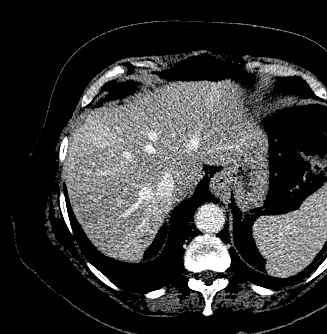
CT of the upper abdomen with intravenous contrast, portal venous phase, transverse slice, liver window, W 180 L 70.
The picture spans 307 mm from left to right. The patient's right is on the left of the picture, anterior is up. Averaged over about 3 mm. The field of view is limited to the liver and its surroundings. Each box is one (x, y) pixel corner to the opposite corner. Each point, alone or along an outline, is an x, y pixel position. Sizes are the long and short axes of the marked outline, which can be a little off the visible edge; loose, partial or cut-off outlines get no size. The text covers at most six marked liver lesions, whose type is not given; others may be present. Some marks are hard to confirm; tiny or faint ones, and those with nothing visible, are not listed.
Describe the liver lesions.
A hypoattenuating lesion is seen in the right liver lobe, toward the back. It is larger on the slices below.
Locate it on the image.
Position: (146, 236).